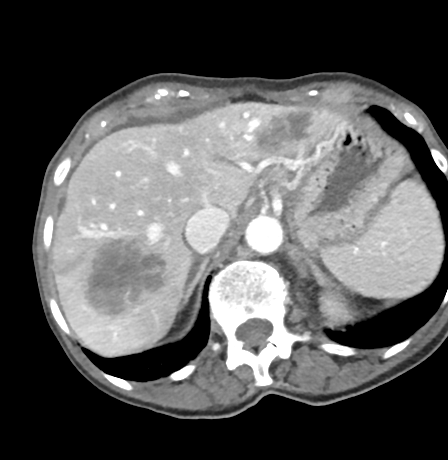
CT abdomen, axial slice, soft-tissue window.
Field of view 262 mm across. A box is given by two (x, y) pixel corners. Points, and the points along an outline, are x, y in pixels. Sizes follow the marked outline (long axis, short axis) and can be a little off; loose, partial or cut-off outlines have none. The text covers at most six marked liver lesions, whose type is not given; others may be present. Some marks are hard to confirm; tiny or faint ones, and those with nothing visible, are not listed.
{"findings": "Two focal liver lesions are marked on this slice. (1) 51 by 40 mm hypoattenuating mass lesion in the right hepatic lobe, within (85, 239)-(167, 315). (2) Hypoattenuating mass lesion, 35 by 20 mm, in the left liver lobe, within (256, 111)-(310, 154).", "appearance": "Lesion 1 measures about 60 HU against about 140 HU in the liver around it. It is heterogeneous, ranging from about 35 to 100 HU.", "impression": "Multiple liver lesions in both lobes, up to 5.1 cm here."}